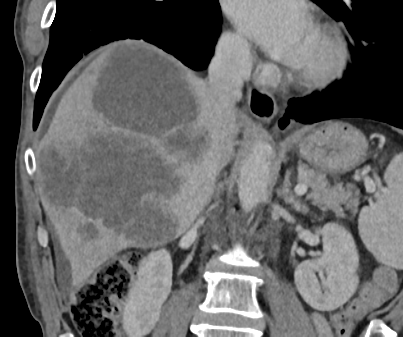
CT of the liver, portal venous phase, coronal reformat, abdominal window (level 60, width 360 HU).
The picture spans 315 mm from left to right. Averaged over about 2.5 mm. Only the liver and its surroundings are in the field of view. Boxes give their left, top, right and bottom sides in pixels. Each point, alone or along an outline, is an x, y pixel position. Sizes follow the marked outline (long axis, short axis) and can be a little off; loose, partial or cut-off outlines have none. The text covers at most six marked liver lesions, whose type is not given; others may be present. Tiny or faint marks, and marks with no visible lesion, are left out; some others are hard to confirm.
- Findings: One marked liver lesion appears as two separate parts on this plane. (1a) Large hypoattenuating part in the right lobe, at (120, 178). (1b) 16 x 15 mm hypoattenuating, poorly enhancing part in the right liver lobe, outline (84, 221) (92, 221) (98, 230) (97, 235) (91, 238) (90, 240) (86, 240) (85, 238) (83, 238) (79, 232) (80, 224).
- Appearance: Part 1a's attenuation is about 30 HU; the adjacent liver is about 85 HU. It may consist of adjoining lesions.